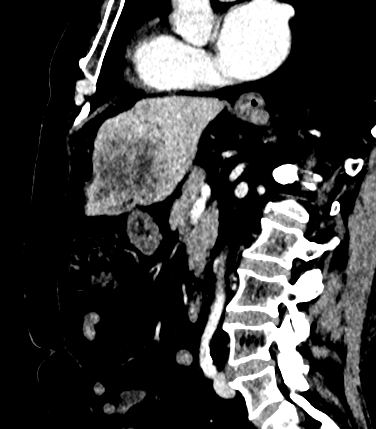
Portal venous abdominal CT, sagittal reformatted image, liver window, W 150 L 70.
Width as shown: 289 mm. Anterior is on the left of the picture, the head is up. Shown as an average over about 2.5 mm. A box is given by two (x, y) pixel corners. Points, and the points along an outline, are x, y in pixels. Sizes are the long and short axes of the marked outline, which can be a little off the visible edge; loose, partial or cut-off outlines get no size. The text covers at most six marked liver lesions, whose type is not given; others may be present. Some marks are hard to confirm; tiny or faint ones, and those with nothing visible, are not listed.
Description: There is a hypoattenuating mass lesion in the left hepatic lobe, measuring about 68 x 58 mm. Its attenuation is about 60 HU; the adjacent liver is about 95 HU. It is partially enhancing, ranging from about 30 to 85 HU. Its edge follows (115, 131) (120, 131) (123, 137) (127, 139) (149, 136) (152, 139) (161, 140) (162, 151) (166, 160) (166, 178) (165, 181) (157, 187) (156, 193) (151, 199) (144, 200) (137, 197) (123, 200) (96, 199) (96, 156) (104, 140).
Impression: Hypoattenuating mass lesion, 6.8 cm, in the left hepatic lobe.